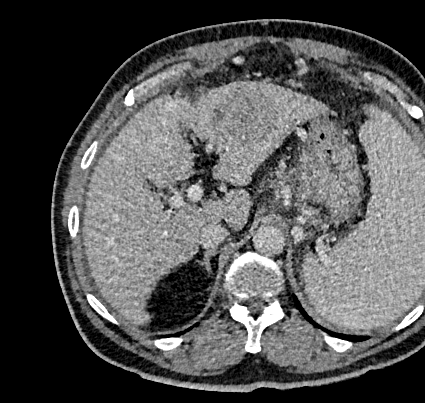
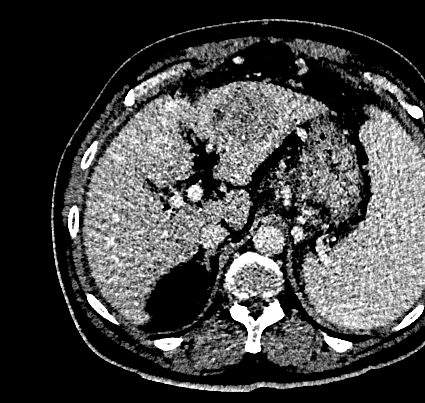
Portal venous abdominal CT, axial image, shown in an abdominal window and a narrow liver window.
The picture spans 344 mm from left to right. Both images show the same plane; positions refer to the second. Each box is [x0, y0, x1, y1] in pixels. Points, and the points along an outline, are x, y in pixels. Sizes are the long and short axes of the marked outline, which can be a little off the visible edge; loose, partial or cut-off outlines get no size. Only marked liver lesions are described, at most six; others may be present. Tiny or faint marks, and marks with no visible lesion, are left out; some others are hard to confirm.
On this image: A round hypoattenuating mass lesion is seen in the left hepatic lobe; it measures about 55 x 51 mm on this slice. It is hypoattenuating to the liver parenchyma by about 20 HU (80 versus 100 HU). Position: [211, 83, 277, 147].
IMPRESSION: Round hypoattenuating mass lesion in the left hepatic lobe, up to 5.5 cm here.